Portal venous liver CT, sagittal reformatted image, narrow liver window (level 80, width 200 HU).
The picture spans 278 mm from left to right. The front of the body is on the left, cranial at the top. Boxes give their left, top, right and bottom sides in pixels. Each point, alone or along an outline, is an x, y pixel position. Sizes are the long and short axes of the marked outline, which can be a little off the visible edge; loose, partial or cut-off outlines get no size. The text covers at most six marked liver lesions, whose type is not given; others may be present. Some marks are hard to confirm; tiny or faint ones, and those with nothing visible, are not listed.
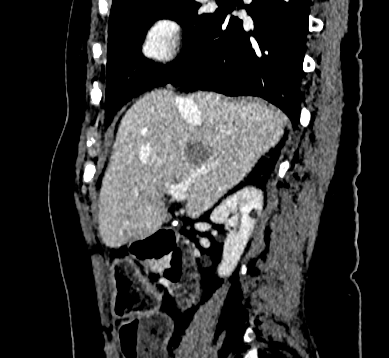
- Findings: This plane shows a rounded hypoattenuating lesion in the right liver lobe, about 20 x 18 mm.
- Appearance: It is hypoattenuating to the liver parenchyma by about 40 HU (65 versus 105 HU).
- Position: left=186, top=140, right=212, bottom=165.
- Impression: Rounded hypoattenuating lesion in the right liver lobe, 2.0 cm on this plane.